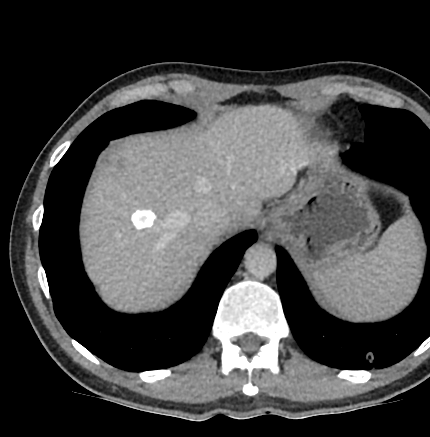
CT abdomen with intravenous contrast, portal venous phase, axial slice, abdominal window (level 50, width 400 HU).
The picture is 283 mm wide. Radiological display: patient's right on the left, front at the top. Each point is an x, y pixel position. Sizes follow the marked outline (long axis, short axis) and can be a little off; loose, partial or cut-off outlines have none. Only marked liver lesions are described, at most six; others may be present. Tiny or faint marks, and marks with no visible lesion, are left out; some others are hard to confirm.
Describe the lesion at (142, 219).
Round markedly hyperattenuating focal lesion in the right hepatic lobe, about 1.5 x 1.3 cm. It contains markedly hyperattenuating material (over 500 HU).
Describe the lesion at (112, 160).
Hypoattenuating focal lesion in the right hepatic lobe, subcapsular. It is larger on the slices below. It measures about 70 HU against about 95 HU in the liver around it.